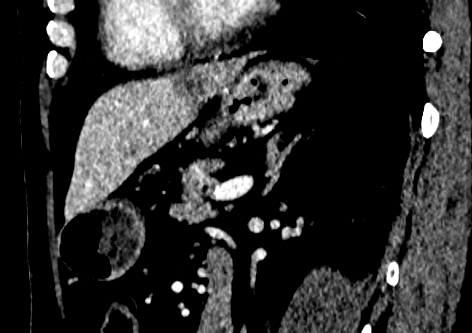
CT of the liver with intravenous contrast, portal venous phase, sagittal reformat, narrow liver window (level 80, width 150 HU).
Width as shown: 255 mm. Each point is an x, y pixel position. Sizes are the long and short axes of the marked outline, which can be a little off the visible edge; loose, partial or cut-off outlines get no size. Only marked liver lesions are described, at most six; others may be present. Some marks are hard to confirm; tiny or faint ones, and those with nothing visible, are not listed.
On this image: This plane shows a hypoattenuating, poorly enhancing focal lesion in the left lobe, about 21 by 19 mm. It measures about 60 HU against about 100 HU in the liver around it.
Impression: Hypoattenuating, poorly enhancing focal lesion in the left lobe, up to 2.1 cm here.